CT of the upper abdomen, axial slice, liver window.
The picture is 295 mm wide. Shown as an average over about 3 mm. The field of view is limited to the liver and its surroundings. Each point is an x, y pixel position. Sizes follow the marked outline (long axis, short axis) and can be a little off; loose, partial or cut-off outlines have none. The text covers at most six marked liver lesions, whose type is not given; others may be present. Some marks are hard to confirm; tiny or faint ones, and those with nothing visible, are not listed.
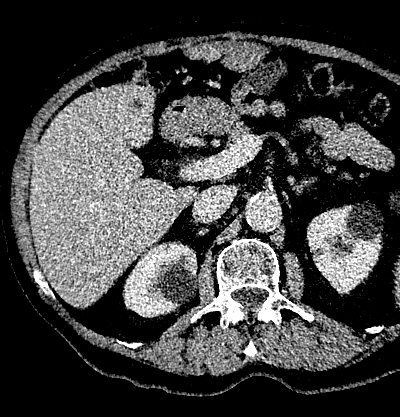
- Findings: Hypoattenuating focal lesion in the liver, about 8 x 6 mm.
- Position: It lies at (137, 104).
- Impression: Hypoattenuating focal lesion in the liver, 8 mm on this slice.